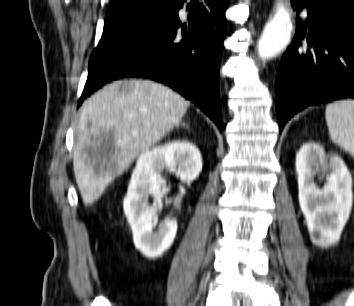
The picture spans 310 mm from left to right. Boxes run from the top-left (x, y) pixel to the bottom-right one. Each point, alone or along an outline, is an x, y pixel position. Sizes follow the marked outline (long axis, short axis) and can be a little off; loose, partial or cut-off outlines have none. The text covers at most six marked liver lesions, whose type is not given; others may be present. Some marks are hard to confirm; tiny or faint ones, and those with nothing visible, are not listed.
CT abdomen with intravenous contrast, portal venous phase, coronal reconstruction, soft-tissue window.
FINDINGS: There are three marked areas on this plane; they are parts of two liver lesions. (1a) Hypoattenuating part, 44 x 37 mm, in the right liver lobe, within (78, 129) to (121, 176). (2) Hypoattenuating lesion, in the right liver lobe, at (123, 86). Only its margin lies in this plane. (1b) Hypoattenuating part, 6 mm, in the right lobe, within (86, 123) to (91, 128). Part 1a is hypoattenuating to the liver parenchyma by about 65 HU (50 versus 115 HU). It is partially enhancing, ranging from about 30 to 85 HU.
Summary: Multiple liver lesions in the right lobe, up to 4.4 cm here. All are hypoattenuating to the liver.